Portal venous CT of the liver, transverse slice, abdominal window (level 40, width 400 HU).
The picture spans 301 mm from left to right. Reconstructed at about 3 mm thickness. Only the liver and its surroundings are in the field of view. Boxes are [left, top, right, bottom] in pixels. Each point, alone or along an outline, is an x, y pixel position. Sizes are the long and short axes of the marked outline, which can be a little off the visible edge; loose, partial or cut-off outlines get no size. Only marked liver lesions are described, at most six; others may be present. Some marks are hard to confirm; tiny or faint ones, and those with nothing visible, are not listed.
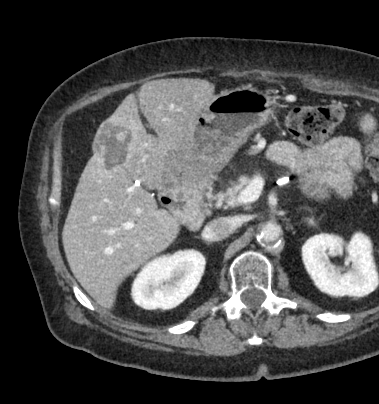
{"findings": "There is an oval hypoattenuating mass in the right liver lobe, toward the front, abutting the liver capsule, measuring about 37 x 28 mm.", "appearance": "It measures about 55 HU against about 110 HU in the liver around it. It enhances only in part, measuring from about 30 to 110 HU. Its margin is well defined.", "position": "Its bounding box is [95, 122, 131, 168].", "impression": "Oval hypoattenuating mass, 3.7 cm, in the right liver lobe."}